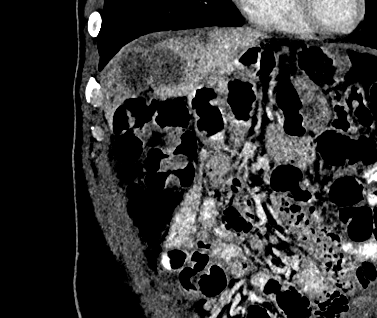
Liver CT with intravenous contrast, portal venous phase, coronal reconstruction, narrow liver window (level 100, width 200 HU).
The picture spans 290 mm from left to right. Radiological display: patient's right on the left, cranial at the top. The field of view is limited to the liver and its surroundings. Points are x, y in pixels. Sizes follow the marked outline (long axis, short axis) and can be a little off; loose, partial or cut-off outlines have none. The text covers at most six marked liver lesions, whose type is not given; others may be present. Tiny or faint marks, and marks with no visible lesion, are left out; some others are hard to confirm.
- Findings: Two marked liver lesions are seen on this plane. (1) Hypoattenuating, poorly enhancing mass, in the liver, subcapsular, at (148, 65). (2) 11 x 9 mm round poorly enhancing, hypoattenuating focal lesion in the liver, at (203, 36).
- Appearance: Lesion 1 measures about 55 HU against about 105 HU in the liver around it.
- Impression: Two liver lesions on this plane.